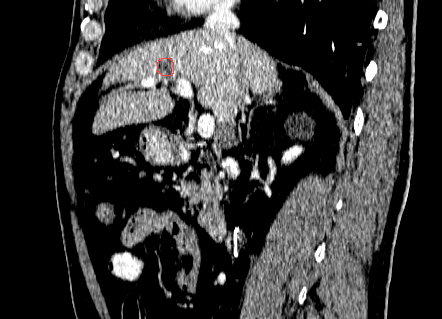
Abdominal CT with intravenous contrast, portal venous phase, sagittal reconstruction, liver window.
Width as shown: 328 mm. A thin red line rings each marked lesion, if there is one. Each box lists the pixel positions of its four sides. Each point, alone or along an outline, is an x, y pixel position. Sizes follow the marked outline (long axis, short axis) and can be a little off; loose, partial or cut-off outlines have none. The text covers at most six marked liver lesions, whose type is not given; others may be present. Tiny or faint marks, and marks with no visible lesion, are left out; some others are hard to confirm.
A rounded hypoattenuating, poorly enhancing lesion is seen in the liver; it measures about 1.3 x 1.2 cm on this plane. It measures about 45 HU against about 90 HU in the liver around it.